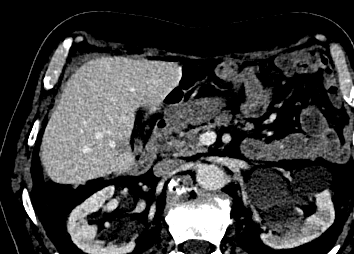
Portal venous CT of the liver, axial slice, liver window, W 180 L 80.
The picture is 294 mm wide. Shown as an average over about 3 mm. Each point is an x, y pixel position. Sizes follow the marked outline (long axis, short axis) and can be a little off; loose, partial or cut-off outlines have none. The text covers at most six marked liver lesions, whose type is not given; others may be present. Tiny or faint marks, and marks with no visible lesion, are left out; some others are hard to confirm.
- Findings: A hypoattenuating lesion is seen in the right hepatic lobe; it measures about 10 x 9 mm on this slice.
- Appearance: It is hypoattenuating to the liver parenchyma by about 30 HU (75 versus 105 HU).
- Position: (122, 146).
- Impression: Hypoattenuating lesion in the right hepatic lobe, 1.0 cm on this slice.